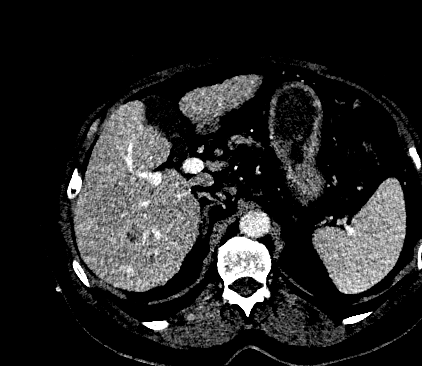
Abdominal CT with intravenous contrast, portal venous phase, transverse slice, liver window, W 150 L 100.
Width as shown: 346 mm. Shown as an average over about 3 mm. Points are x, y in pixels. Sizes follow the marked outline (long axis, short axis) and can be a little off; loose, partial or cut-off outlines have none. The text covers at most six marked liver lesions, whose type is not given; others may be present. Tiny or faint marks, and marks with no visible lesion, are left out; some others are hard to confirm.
- Findings: This slice shows a rounded hypoattenuating lesion in the liver, about 1.4 x 1.3 cm.
- Appearance: It is hypoattenuating to the liver parenchyma by about 25 HU (80 versus 105 HU).
- Position: (134, 233).
- Impression: Rounded hypoattenuating lesion in the liver, up to 1.4 cm here.